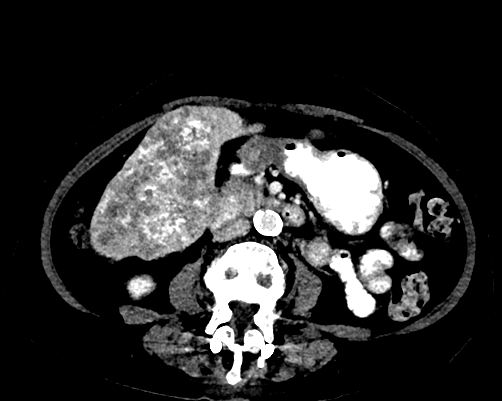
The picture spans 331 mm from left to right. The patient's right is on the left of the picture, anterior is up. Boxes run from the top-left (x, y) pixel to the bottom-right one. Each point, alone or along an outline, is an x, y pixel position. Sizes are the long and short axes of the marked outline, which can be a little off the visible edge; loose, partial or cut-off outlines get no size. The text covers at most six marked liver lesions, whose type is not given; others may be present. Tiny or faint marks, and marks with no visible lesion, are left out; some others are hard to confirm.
CT of the liver, portal venous phase, axial image, liver window, W 200 L 100.
{"findings": "This slice shows a large heterogeneously enhancing lesion mainly in the right lobe, subcapsular.", "appearance": "Its values run from about 80 to 175 HU.", "position": "(165, 194).", "impression": "Large heterogeneously enhancing lesion mainly in the right lobe."}